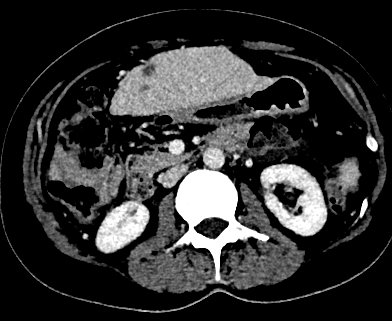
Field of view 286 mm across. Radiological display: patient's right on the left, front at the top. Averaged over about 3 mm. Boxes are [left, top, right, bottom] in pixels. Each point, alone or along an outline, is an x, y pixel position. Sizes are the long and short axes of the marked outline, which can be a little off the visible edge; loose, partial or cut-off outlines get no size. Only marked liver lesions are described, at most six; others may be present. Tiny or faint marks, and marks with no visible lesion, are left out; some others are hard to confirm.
Abdominal CT with intravenous contrast, portal venous phase, transverse slice, narrow liver window (level 80, width 160 HU).
This slice shows a poorly enhancing, hypoattenuating lesion in the liver, about 11 by 9 mm. It measures about 45 HU against about 100 HU in the liver around it. It is well circumscribed. Location on the image: [142, 64, 154, 76].